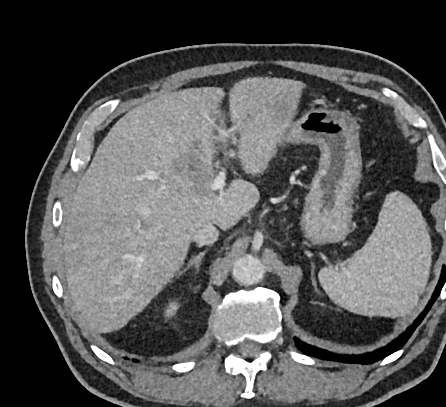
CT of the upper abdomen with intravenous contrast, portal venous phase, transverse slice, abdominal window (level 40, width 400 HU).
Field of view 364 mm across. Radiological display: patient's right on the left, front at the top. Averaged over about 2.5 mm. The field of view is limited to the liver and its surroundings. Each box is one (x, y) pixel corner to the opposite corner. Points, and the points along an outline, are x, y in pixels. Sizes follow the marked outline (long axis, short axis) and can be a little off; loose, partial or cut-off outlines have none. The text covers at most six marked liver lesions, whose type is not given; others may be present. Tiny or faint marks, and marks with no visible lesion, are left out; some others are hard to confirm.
Three focal liver lesions are marked on this slice. (1) 46 by 31 mm poorly enhancing, hypoattenuating lesion in the liver, outline 195,140 200,141 206,154 208,163 213,172 213,179 210,183 209,188 202,195 196,195 193,193 191,190 191,183 187,179 175,173 172,168 172,161 177,158. (2) Hypoattenuating lesion, in the left hepatic lobe, subcapsular, at (282, 108). (3) Hypoattenuating lesion, 4 mm, in the right hepatic lobe, outline 143,223 145,223 146,226 143,226 142,224. Lesion 3 is too small to characterize. Lesion 1 is hypoattenuating to the liver parenchyma by about 30 HU (60 versus 90 HU).